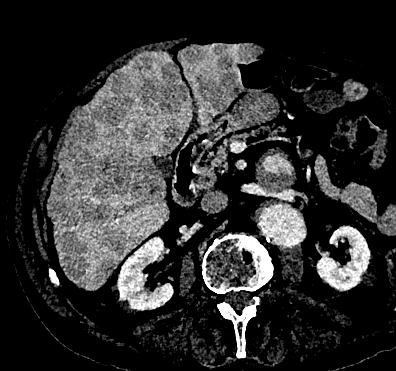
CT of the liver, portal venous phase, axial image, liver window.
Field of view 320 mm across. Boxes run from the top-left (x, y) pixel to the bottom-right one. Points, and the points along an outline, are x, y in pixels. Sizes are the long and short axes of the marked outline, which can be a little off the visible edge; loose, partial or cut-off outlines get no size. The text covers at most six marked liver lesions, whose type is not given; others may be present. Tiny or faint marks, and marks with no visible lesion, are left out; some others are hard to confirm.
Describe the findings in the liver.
One marked liver lesion appears as at least five separate parts on this slice. (1a) Large hypoattenuating part mainly in the right lobe, subcapsular, at (86, 168). (1b) Hypoattenuating part in the left hepatic lobe, abutting the liver capsule, at (215, 93). (1c) Hypoattenuating part in the liver, subcapsular, at (172, 135). (1d) 16 by 10 mm oval hypoattenuating part in the left hepatic lobe, subcapsular, within (241, 46) to (259, 59). (1e) 13 by 11 mm hypoattenuating part in the left hepatic lobe, within (186, 49) to (200, 62).
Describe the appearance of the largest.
Part 1a is hypoattenuating to the liver parenchyma by about 20 HU (75 versus 95 HU). It may consist of adjoining lesions.